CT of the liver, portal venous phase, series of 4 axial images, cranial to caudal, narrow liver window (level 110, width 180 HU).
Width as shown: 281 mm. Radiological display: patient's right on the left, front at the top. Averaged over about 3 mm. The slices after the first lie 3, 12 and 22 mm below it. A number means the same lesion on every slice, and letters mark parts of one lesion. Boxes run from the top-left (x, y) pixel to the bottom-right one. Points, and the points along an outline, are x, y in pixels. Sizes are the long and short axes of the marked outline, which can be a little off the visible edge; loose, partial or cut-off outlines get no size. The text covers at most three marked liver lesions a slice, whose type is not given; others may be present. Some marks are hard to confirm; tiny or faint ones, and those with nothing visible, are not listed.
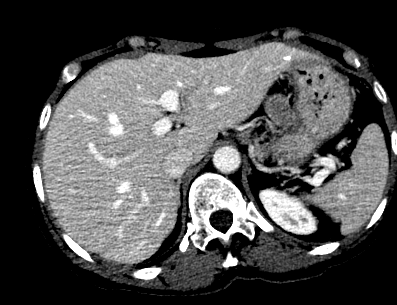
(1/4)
(1) This slice shows a markedly hyperattenuating focal lesion in the left lobe, about 0.6 x 0.4 cm. It is too small to characterize. Its bounding box is (283, 56) to (291, 61).
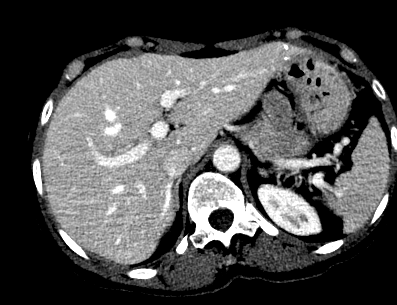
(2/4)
Two focal liver lesions are marked on this slice. (2) 0.5 cm hyperattenuating lesion in the left liver lobe, within (284, 46) to (290, 51). (1) 0.4 cm hyperattenuating lesion in the left liver lobe, within (284, 56) to (288, 60). At this size, both are too small to characterize.
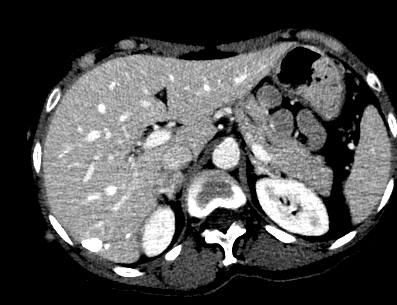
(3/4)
(3) This slice shows an oval markedly hyperattenuating lesion in the right lobe, posteriorly, about 1.4 x 1.0 cm. A markedly hyperattenuating focus of over 1000 HU lies within it at (95, 244). Position: (83, 237) to (101, 251).
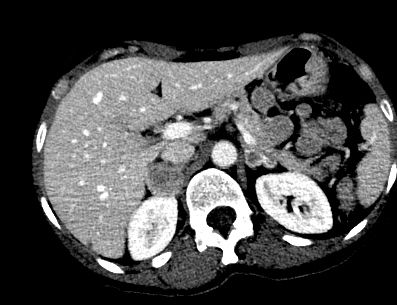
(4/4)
(4) There is a hypoattenuating focal lesion in the right liver lobe, toward the back, measuring about 0.4 cm. At this size it is too small to characterize. Location on the image: (88, 245) to (92, 249).
Summary: The scan holds four marked liver lesions in both lobes. The largest is 1.5 x 1.1 x 1.3 cm in extent (transverse x anteroposterior x craniocaudal), about 1 mL.